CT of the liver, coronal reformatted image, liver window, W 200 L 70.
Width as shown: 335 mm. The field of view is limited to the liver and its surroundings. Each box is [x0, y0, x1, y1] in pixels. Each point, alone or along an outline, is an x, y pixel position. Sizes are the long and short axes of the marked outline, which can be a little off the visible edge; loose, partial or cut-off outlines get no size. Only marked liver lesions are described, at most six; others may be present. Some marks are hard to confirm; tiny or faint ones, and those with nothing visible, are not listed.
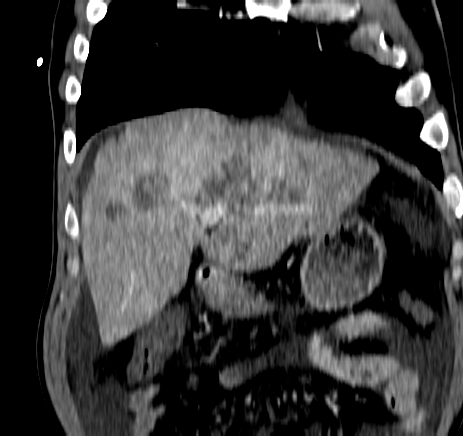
This plane shows five marked areas, which belong to two liver lesions. (1a) Large lobulated hypoattenuating part in the left lobe, at (273, 201). (1b) Oval hypoattenuating part, 3.4 x 2.6 cm, in the liver, outline 143,173 165,173 168,180 168,189 165,200 160,204 160,207 155,207 154,210 148,210 147,213 142,213 141,210 136,210 135,207 132,207 131,203 131,194 135,180 138,179 138,176 142,176. (2) Slightly hypoattenuating lesion in the left hepatic lobe, at (241, 250). (1c) 1.7 x 1.5 cm rounded hypoattenuating part in the right hepatic lobe, outline 110,201 122,201 123,204 126,204 128,213 126,214 126,217 123,218 123,220 108,220 105,213 105,208 106,204 109,204. (1d) Part, in the right hepatic lobe, at (115, 138). Part 1a measures about 60 HU against about 80 HU in the liver around it. It is heterogeneous, ranging from about 40 to 100 HU. Its outline is notched, as when neighboring lesions touch.